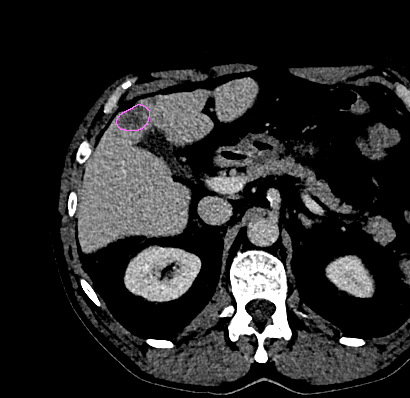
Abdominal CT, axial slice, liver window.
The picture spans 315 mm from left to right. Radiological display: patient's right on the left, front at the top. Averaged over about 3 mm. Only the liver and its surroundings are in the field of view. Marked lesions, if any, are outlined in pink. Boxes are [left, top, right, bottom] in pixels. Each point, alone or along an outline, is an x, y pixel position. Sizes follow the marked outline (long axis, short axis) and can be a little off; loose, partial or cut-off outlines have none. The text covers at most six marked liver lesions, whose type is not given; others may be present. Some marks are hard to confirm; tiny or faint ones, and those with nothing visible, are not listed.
Description: There is an oval hypoattenuating focal lesion mainly in the right lobe, abutting the liver capsule, measuring about 2.6 x 1.6 cm. It is hypoattenuating to the liver parenchyma by about 30 HU (50 versus 80 HU).
Impression: Oval hypoattenuating focal lesion, 2.6 cm, mainly in the right lobe.